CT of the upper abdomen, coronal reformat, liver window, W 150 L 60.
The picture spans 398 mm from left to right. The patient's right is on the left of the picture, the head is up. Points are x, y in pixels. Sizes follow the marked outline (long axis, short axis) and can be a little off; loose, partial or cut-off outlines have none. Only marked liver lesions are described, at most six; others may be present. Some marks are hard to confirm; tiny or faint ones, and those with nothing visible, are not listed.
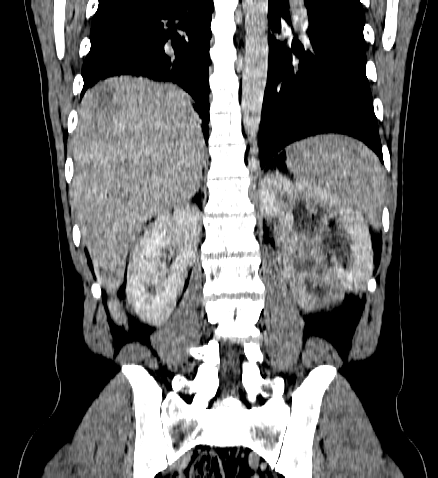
This plane shows two marked liver lesions. (1) Slightly hypoattenuating lesion in the right hepatic lobe, at (100, 106). This plane passes near its edge. (2) Hypoattenuating lesion, in the right liver lobe, at (109, 274). Lesion 1's attenuation is about 60 HU; the adjacent liver is about 70 HU.